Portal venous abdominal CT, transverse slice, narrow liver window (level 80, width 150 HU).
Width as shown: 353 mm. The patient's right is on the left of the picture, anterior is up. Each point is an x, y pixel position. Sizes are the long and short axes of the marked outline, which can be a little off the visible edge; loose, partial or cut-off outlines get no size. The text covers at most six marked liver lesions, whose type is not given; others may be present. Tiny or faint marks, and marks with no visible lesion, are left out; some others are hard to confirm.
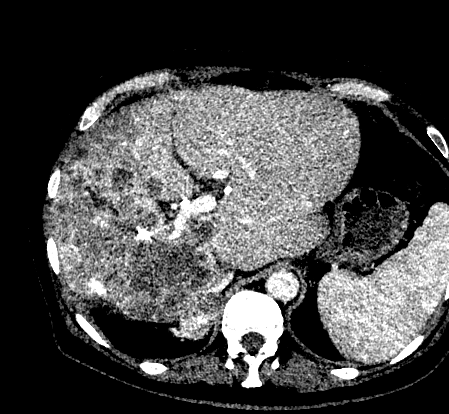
- Findings: This slice shows two marked areas that join into one lesion outside it. (1a) Large lobulated heterogeneous part, mostly in the right hepatic lobe, at (116, 250). (1b) Hypoattenuating part, 14 x 12 mm, in the liver, at (152, 186).
- Appearance: Part 1a is heterogeneous, ranging from about 35 to 125 HU. It may consist of adjoining lesions. It contains markedly hyperattenuating material (over 1000 HU).